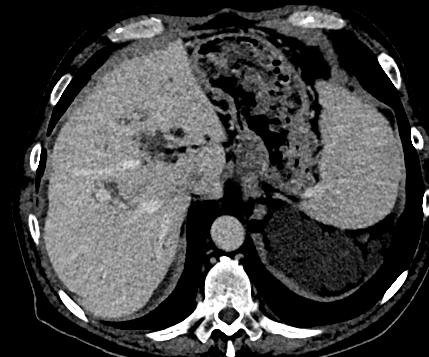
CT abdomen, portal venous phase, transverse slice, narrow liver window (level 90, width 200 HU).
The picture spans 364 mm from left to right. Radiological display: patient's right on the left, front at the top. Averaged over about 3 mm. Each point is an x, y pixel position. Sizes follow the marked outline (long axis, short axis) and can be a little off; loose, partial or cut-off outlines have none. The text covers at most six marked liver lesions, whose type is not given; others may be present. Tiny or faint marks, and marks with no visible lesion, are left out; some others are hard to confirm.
- Findings: This slice shows four marked liver lesions. (1) Hypoattenuating, poorly enhancing focal lesion, in the liver, at (155, 145). (2) Oval hypoattenuating lesion, 1.2 x 0.8 cm, in the left liver lobe, at (177, 133). (3) Hypoattenuating lesion, 0.5 cm, in the left liver lobe, at (207, 138). (4) 0.3 cm hypoattenuating lesion in the left lobe, at (170, 79). At this size, lesions 3 and 4 are too small to characterize.
- Appearance: Lesion 1 is hypoattenuating to the liver parenchyma by about 55 HU (40 versus 95 HU).
- Impression: Four liver lesions on this slice. All are hypoattenuating to the liver.